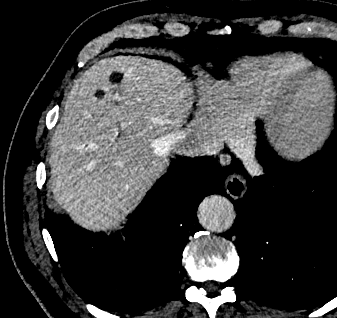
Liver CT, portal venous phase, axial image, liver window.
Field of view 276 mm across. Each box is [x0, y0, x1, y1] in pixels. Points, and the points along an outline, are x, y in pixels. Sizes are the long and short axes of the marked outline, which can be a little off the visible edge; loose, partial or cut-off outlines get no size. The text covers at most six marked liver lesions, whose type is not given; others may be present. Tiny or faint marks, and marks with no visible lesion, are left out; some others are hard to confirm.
{"findings": "Two marked liver lesions are seen on this slice. (1) 12 x 10 mm hypoattenuating lesion in the liver, within [109, 72, 122, 83]. (2) Hypoattenuating lesion in the liver, at (99, 94). This slice passes near its lower end.", "appearance": "Lesion 1 measures about 5 HU against about 120 HU in the liver around it. It is well circumscribed.", "impression": "Two liver lesions, the largest 1.2 cm on this slice."}